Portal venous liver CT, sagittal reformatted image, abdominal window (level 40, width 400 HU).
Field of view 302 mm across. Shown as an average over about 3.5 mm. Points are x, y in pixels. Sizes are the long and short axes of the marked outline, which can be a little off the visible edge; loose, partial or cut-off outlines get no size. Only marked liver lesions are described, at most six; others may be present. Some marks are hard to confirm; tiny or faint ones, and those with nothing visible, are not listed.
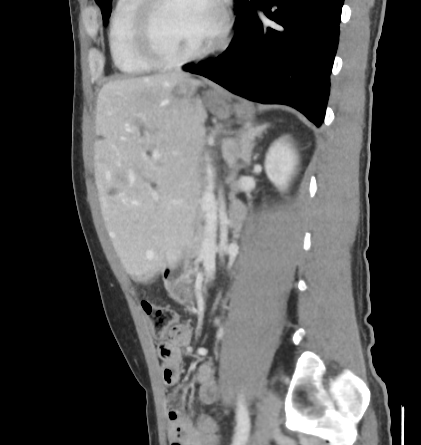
- Findings: This plane shows at least four marked areas, which belong to at least three liver lesions. (1) 1.6 x 1.2 cm hypoattenuating focal lesion in the left hepatic lobe, at (182, 90). (2a) Part in the left liver lobe, at (119, 178). This plane passes near its edge. (3) 0.5 cm hypoattenuating lesion in the left lobe, at (99, 137). (2b) Hypoattenuating part, in the left hepatic lobe, at (111, 191). This plane passes near its edge. Lesion 3 is too small to characterize.
- Appearance: Lesion 1 is hypoattenuating to the liver parenchyma by about 30 HU (75 versus 105 HU).
- Impression: Multiple liver lesions in the left lobe.